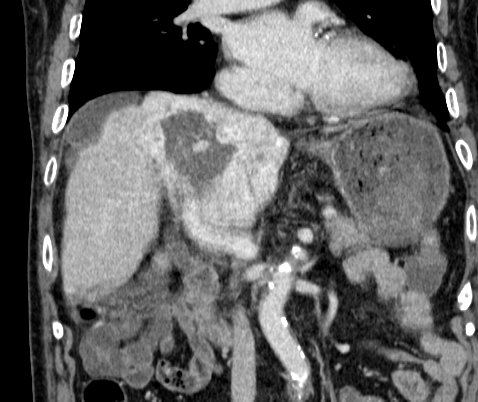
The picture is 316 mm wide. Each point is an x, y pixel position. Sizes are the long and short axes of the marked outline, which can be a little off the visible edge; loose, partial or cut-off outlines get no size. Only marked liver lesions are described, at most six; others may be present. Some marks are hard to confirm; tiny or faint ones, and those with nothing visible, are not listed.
Abdominal CT, portal venous phase, coronal reformatted image, abdominal window (level 60, width 360 HU).
Findings: A large lobulated mass lesion with heterogeneous enhancement is seen in the liver, subcapsular. It enhances only in part, measuring from about 30 to 180 HU. Its outline is notched, as when neighboring lesions touch. Location on the image: (210, 152).
IMPRESSION: Large lobulated mass lesion with heterogeneous enhancement in the liver.